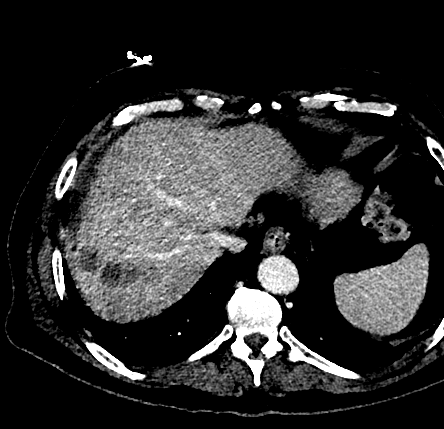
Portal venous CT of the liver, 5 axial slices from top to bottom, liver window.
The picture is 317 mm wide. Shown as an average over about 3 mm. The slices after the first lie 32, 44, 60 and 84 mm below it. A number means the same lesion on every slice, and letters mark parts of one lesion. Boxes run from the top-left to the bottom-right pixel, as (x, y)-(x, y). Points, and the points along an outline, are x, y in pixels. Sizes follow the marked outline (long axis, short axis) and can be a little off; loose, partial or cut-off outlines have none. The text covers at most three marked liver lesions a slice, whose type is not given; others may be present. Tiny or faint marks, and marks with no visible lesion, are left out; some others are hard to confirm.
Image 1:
(1) A lobulated poorly enhancing, hypoattenuating lesion is seen in the right liver lobe; it measures about 45 by 18 mm overall on this slice. It measures about 45 HU against about 85 HU in the liver around it. It may consist of adjoining lesions. Its outline runs through (82, 249) (95, 251) (104, 264) (120, 263) (134, 266) (137, 270) (137, 275) (133, 280) (125, 283) (118, 283) (114, 285) (105, 283) (101, 280) (100, 274) (97, 270) (88, 271) (82, 269) (79, 266) (78, 256).
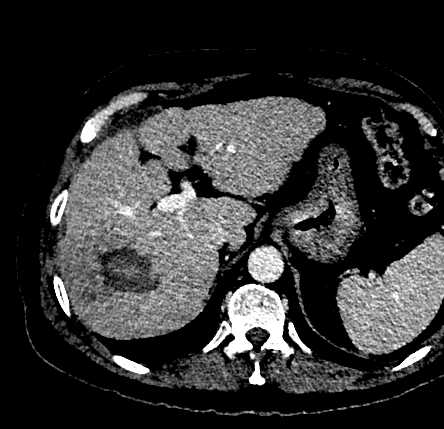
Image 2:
(2) There is a lobulated hypoattenuating, poorly enhancing mass in the right lobe, posteriorly, measuring about 55 by 35 mm overall. It measures about 40 HU against about 80 HU in the liver around it. It could be a cluster of lesions or two adjacent lesions that have merged. Position: (84, 246)-(159, 300).
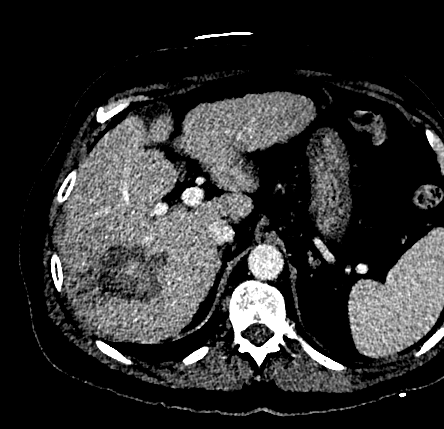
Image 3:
(2) Large hypoattenuating lesion in the right hepatic lobe. Its attenuation is about 50 HU; the adjacent liver is about 85 HU. It is partially enhancing, ranging from about 15 to 80 HU. Location on the image: (128, 272).
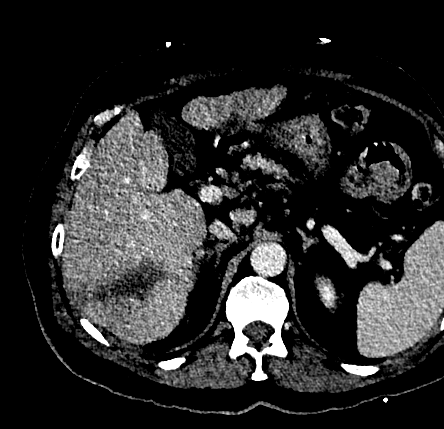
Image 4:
(2) Lobulated poorly enhancing, hypoattenuating lesion in the right hepatic lobe, about 67 by 26 mm overall. It is hypoattenuating to the liver parenchyma by about 45 HU (35 versus 80 HU). It could be a cluster of lesions or two adjacent lesions that have merged. Outline: (145, 259) (152, 261) (165, 272) (164, 279) (151, 291) (145, 299) (130, 300) (126, 302) (112, 302) (109, 304) (103, 304) (91, 299) (81, 303) (75, 299) (75, 295) (82, 290) (90, 292) (99, 291) (110, 281) (116, 278) (126, 268) (137, 265).
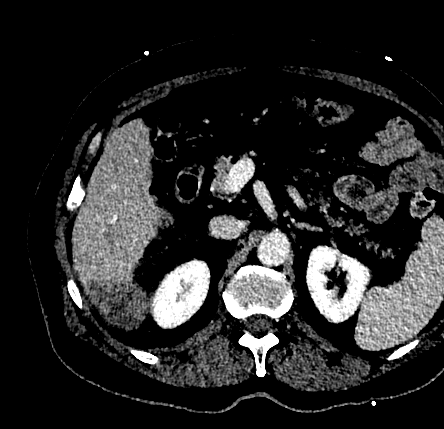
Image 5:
(2) There is a poorly enhancing, hypoattenuating lesion in the right liver lobe, posteriorly. It measures about 45 HU against about 85 HU in the liver around it. It lies at (120, 303).
Impression: Two marked liver lesions are seen on these slices in the right lobe.